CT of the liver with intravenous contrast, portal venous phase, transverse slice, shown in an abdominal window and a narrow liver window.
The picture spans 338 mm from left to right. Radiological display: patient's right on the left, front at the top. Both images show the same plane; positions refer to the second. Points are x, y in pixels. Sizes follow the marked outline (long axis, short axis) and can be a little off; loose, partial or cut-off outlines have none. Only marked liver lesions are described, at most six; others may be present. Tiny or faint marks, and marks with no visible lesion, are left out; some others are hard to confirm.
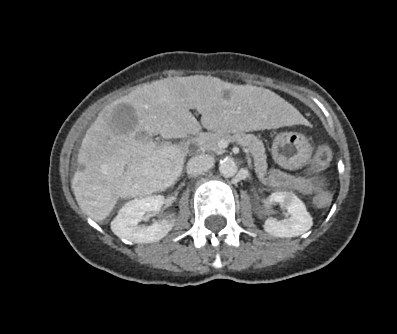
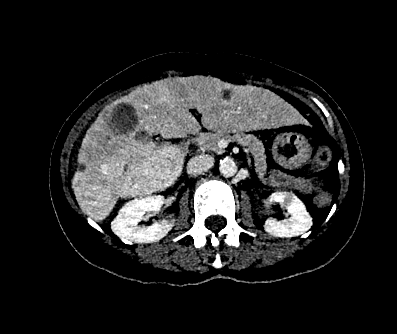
There are four marked areas on this slice; they are parts of three liver lesions. (1a) Poorly enhancing, hypoattenuating part, 30 x 28 mm, in the right liver lobe, anteriorly, at (122, 118). (1b) Hypoattenuating part, 11 x 9 mm, in the right liver lobe, at (143, 135). (2) Hypoattenuating lesion in the left lobe, at (226, 94). It is larger on the slices below. (3) Hypoattenuating lesion, 6 mm, in the right hepatic lobe, at (82, 167). Lesion 3 is too small to characterize. Part 1a is hypoattenuating to the liver parenchyma by about 45 HU (50 versus 95 HU).